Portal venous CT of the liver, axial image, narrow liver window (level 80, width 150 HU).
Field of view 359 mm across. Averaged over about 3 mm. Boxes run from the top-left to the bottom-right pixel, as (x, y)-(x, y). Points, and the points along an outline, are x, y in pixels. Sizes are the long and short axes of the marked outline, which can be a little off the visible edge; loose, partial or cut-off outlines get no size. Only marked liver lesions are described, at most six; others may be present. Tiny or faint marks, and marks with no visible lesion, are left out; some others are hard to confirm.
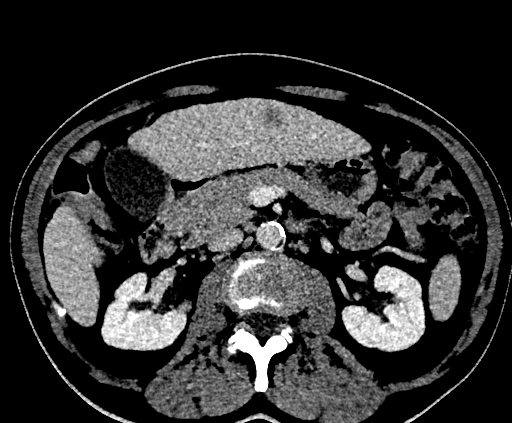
This slice shows a round hypoattenuating focal lesion in the left liver lobe, about 1.6 x 1.3 cm. It is hypoattenuating to the liver parenchyma by about 30 HU (70 versus 100 HU). Its bounding box is (264, 105)-(281, 125).